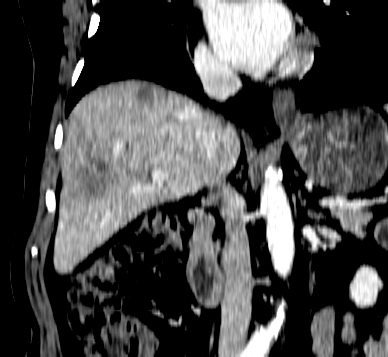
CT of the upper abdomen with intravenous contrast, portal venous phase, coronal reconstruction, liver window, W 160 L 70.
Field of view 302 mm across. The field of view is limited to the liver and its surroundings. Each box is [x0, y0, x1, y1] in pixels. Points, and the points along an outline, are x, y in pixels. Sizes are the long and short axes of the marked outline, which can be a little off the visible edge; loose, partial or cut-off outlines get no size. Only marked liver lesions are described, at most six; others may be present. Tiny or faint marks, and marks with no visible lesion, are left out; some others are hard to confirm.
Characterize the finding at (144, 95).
Rounded hypoattenuating, poorly enhancing focal lesion in the right lobe. Only its margin lies in this plane. It measures about 50 HU against about 85 HU in the liver around it.
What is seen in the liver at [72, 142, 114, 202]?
Hypoattenuating mass in the right lobe, about 47 by 32 mm. It is hypoattenuating to the liver parenchyma by about 20 HU (65 versus 85 HU).